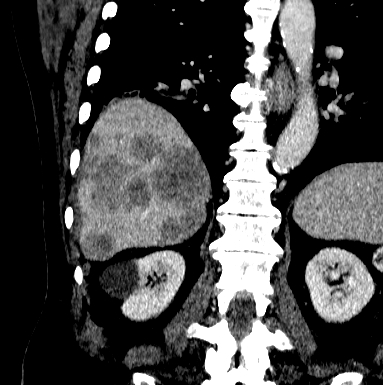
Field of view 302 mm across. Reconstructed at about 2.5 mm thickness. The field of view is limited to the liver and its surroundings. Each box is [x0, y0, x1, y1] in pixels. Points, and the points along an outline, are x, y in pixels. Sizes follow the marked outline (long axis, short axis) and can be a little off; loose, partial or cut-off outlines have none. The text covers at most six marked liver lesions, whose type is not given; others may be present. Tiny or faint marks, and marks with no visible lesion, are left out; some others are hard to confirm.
Abdominal CT, portal venous phase, coronal reformatted image, liver window, W 200 L 80.
There are four marked areas on this plane; they are parts of three liver lesions. (1a) Hypoattenuating part mostly in the right hepatic lobe, subcapsular, 104 x 69 mm overall, within [86, 134, 208, 240]. (2) 28 x 23 mm hypoattenuating, poorly enhancing focal lesion in the right hepatic lobe, subcapsular, within [82, 232, 116, 259]. (1b) 12 x 11 mm poorly enhancing, hypoattenuating part in the right lobe, subcapsular, within [88, 133, 100, 147]. (3) Hypoattenuating lesion in the right hepatic lobe, at (117, 137). Part 1a is hypoattenuating to the liver parenchyma by about 35 HU (60 versus 95 HU). It may consist of adjoining lesions.